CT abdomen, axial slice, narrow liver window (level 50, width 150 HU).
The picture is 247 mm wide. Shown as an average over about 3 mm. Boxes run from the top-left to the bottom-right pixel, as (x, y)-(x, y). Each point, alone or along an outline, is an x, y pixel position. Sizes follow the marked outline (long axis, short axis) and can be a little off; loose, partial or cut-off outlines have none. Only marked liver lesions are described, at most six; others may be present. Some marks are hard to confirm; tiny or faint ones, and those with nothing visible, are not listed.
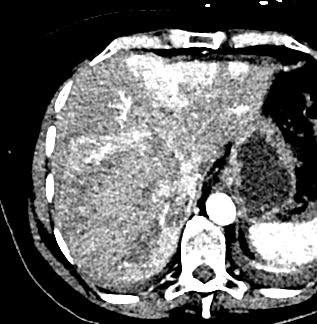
Findings: A large heterogeneous mass lesion is seen mainly in the right lobe. Position: (122, 206).
Impression: Large heterogeneous mass lesion mainly in the right lobe on this slice.